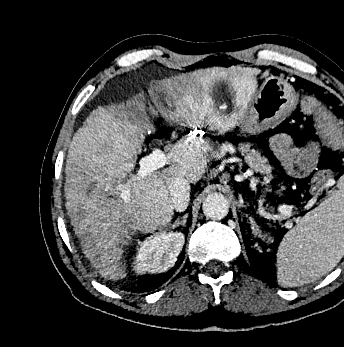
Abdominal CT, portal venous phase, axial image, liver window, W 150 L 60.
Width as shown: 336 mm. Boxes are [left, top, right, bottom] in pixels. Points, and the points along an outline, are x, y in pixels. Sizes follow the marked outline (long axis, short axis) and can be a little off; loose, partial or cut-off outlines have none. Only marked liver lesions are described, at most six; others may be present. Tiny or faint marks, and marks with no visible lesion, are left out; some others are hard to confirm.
On this image: This slice shows two marked liver lesions. (1) Ovoid hypoattenuating lesion, 3.2 x 2.3 cm, in the left hepatic lobe, outline 219,80 226,81 230,85 234,93 232,107 228,111 222,111 217,109 214,106 213,100 210,94 212,86 216,81. (2) Hypoattenuating focal lesion, mostly in the left hepatic lobe, at (165, 101). This slice passes near its lower end. Lesion 1 measures about 25 HU against about 85 HU in the liver around it. It enhances only in part, measuring from about 10 to 80 HU.
Summary: Two liver lesions in the left lobe on this slice.